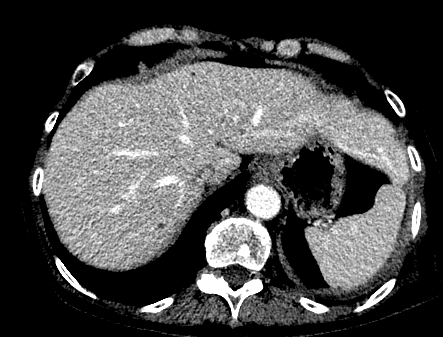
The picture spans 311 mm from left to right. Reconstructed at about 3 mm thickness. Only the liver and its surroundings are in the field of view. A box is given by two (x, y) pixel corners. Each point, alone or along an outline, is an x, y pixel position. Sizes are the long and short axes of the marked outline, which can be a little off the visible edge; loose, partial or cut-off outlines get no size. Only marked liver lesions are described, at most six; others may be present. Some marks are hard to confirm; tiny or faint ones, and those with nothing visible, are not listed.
CT of the upper abdomen, portal venous phase, transverse slice, liver window.
FINDINGS: This slice shows a hypoattenuating lesion in the right lobe, toward the back, about 5 mm. It is too small to characterize. Location on the image: (158, 223)-(164, 228).
IMPRESSION: Hypoattenuating lesion in the right lobe, 5 mm on this slice.